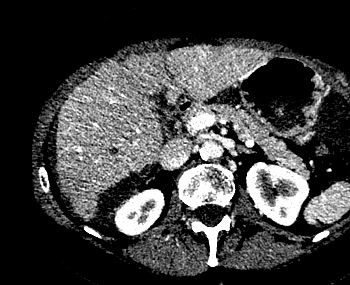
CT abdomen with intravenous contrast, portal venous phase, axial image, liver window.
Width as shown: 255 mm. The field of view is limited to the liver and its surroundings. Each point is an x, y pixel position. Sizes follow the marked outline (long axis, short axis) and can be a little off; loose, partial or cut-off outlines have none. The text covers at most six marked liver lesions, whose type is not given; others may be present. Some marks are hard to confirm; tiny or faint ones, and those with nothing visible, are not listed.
A hypoattenuating lesion is seen in the right hepatic lobe; it measures about 6 mm on this slice. At this size it is too small to characterize. Position: (113, 151).